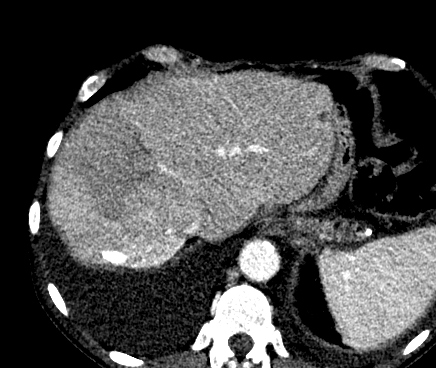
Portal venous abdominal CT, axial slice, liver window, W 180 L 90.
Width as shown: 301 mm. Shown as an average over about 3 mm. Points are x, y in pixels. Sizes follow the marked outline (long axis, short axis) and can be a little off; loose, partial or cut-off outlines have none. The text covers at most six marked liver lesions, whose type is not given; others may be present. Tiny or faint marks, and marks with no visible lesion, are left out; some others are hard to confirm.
FINDINGS: This slice shows three marked liver lesions. (1) Slightly hypoattenuating mass, mostly in the right hepatic lobe, at (108, 176). (2) Hypoattenuating lesion, 0.8 cm, in the left hepatic lobe, at (322, 117). (3) Hyperattenuating lesion in the right lobe, at (111, 256). It is larger on the slices above. At this size, lesion 2 is too small to characterize. Lesion 1 measures about 85 HU against about 100 HU in the liver around it.
Summary: Three liver lesions in both lobes on this slice.